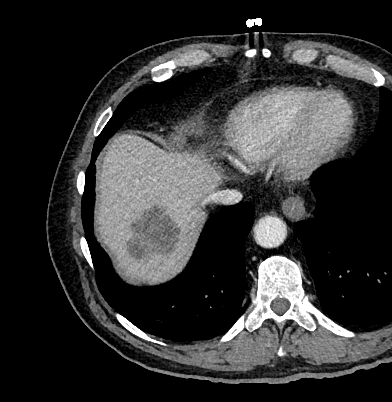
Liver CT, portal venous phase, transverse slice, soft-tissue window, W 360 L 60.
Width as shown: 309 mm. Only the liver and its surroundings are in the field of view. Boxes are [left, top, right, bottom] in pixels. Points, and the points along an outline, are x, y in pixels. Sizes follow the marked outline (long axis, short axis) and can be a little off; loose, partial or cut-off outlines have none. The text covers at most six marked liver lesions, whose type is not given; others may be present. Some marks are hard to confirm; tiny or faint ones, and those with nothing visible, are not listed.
FINDINGS: A hypoattenuating, poorly enhancing mass lesion is seen in the right hepatic lobe; it measures about 46 x 40 mm on this slice. It measures about 45 HU against about 100 HU in the liver around it. Its outline runs through 152,206 158,206 163,208 173,219 179,228 178,240 174,249 169,253 158,253 146,259 138,259 130,256 127,252 127,242 132,235 131,223 144,210.
IMPRESSION: Hypoattenuating, poorly enhancing mass lesion in the right hepatic lobe, 4.6 cm on this slice.